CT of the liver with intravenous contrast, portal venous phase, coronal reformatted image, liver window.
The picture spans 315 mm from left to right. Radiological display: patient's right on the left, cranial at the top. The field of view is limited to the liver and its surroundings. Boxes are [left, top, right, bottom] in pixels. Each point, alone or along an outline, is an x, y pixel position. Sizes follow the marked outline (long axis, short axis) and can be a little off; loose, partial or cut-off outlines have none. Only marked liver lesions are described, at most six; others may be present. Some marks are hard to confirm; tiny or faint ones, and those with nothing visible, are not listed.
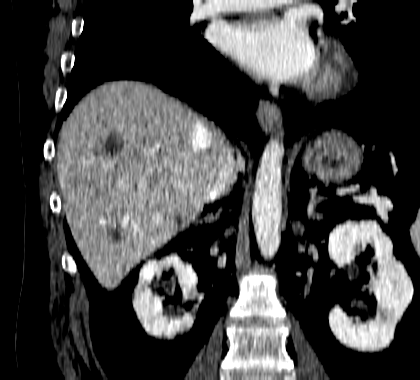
At least three marked liver lesions are seen on this plane. (1) 2.2 x 1.7 cm hypoattenuating, poorly enhancing lesion in the right lobe, within [102, 132, 123, 159]. (2) Round hypoattenuating, poorly enhancing lesion, 1.3 x 1.1 cm, in the right lobe, within [108, 228, 122, 243]. (3) Hypoattenuating lesion in the right hepatic lobe, at (179, 221). Lesion 1's attenuation is about 55 HU; the adjacent liver is about 110 HU.